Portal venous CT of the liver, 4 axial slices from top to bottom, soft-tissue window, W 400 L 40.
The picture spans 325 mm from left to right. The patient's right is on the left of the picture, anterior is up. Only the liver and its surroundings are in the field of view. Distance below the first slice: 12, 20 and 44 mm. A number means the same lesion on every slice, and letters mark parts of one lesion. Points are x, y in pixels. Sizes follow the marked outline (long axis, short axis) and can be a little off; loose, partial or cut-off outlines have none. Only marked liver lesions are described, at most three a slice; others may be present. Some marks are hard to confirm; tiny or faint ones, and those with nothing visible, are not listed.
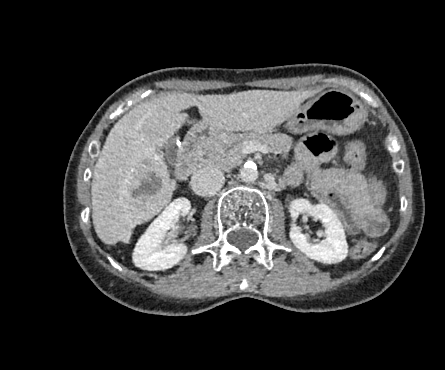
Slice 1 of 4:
(1) A hypoattenuating lesion is seen in the right liver lobe. It measures about 95 HU against about 120 HU in the liver around it. It is partially enhancing, ranging from about 30 to 135 HU. Location on the image: (148, 178).
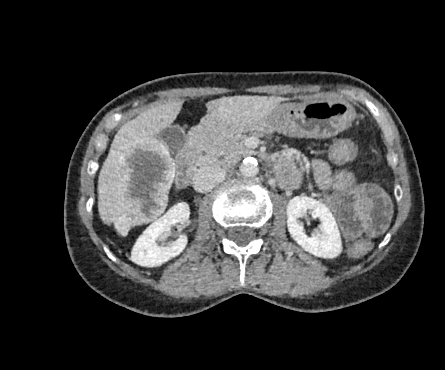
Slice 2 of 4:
(1) Hypoattenuating lesion in the right liver lobe, about 54 x 36 mm. It is hypoattenuating to the liver parenchyma by about 70 HU (50 versus 120 HU). It is partially enhancing, ranging from about 15 to 135 HU.
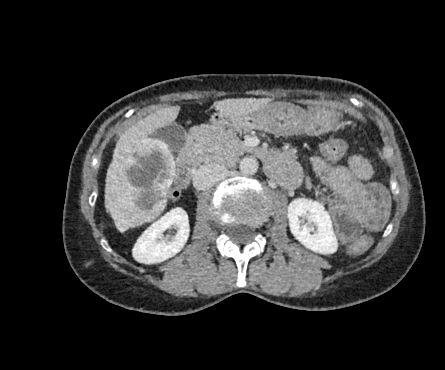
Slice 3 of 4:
(1) Ovoid hypoattenuating lesion in the right lobe, about 56 x 34 mm. It measures about 65 HU against about 120 HU in the liver around it. It is partially enhancing, ranging from about 20 to 135 HU.
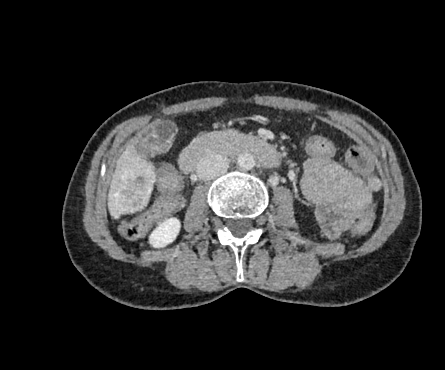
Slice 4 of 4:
(1) A lesion with heterogeneous contrast enhancement is seen in the right lobe. It is larger on the slices above. It ranges from about 65 to 140 HU. It lies at (140, 179).
Conclusion: The scan holds one marked liver lesion in the right lobe.